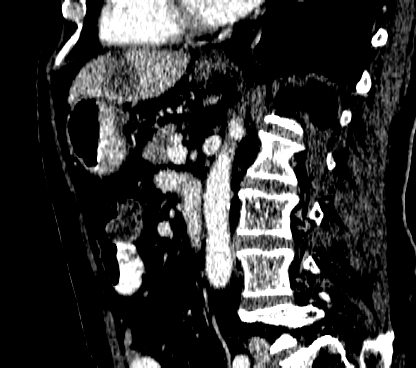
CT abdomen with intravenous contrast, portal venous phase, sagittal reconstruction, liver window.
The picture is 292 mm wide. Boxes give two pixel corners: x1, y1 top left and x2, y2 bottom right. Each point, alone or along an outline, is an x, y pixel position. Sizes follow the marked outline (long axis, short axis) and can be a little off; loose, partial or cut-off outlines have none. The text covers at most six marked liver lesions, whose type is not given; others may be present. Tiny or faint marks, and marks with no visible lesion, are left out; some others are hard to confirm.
Findings: An ovoid hypoattenuating mass lesion is seen in the left liver lobe; it measures about 3.7 x 2.6 cm on this plane. It is hypoattenuating to the liver parenchyma by about 40 HU (70 versus 110 HU). It lies within x1=102 y1=48 x2=139 y2=98.
Conclusion: Ovoid hypoattenuating mass lesion, 3.7 cm, in the left liver lobe.